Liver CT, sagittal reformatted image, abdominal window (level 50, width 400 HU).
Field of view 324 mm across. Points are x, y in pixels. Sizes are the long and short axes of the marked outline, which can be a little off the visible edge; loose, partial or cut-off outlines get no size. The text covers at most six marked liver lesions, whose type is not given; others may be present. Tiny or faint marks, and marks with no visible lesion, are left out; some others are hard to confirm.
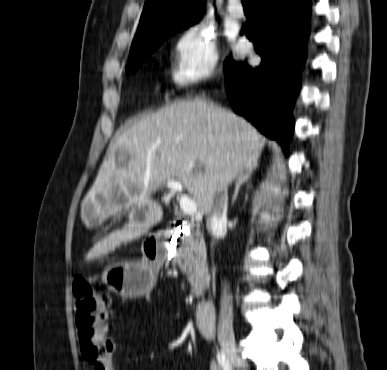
Findings: Three marked liver lesions are seen on this plane. (1) Lobulated hypoattenuating lesion in the left hepatic lobe, at (121, 199). (2) Hypoattenuating lesion, 2.1 x 1.6 cm, in the left liver lobe, at (122, 156). (3) 1.2 x 1.2 cm rounded hypoattenuating lesion in the liver, at (198, 167). Lesion 1 measures about 65 HU against about 110 HU in the liver around it. Its attenuation is heterogeneous, from about 20 to 115 HU. Its outline is notched, as when neighboring lesions touch.
Impression: Multiple liver lesions. All are hypoattenuating to the liver.